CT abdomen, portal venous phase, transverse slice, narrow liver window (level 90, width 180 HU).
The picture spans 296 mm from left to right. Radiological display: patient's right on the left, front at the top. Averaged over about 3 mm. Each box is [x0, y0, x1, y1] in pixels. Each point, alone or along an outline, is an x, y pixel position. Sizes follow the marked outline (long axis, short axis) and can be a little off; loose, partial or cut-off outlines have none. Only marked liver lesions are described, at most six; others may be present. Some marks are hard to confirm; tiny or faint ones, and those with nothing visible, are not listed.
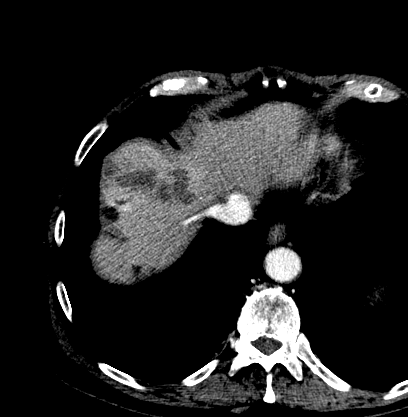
Description: Two marked liver lesions are seen on this slice. (1) Lobulated hypoattenuating, poorly enhancing mass lesion, 5.8 x 2.5 cm overall, mostly in the right hepatic lobe, outline 176,168 182,168 187,172 188,187 193,194 193,198 189,203 183,203 176,200 162,201 147,192 121,186 116,181 116,178 119,176 143,169 151,169 156,173 156,176 158,178 165,179 168,177 170,172. (2) 1.4 x 1.2 cm hypoattenuating lesion in the right liver lobe, subcapsular, outline 105,206 114,207 116,209 118,212 118,217 116,220 107,221 101,216 101,209. Lesion 1 is hypoattenuating to the liver parenchyma by about 35 HU (60 versus 95 HU). Its outline is notched, as when neighboring lesions touch.
Conclusion: Multiple liver lesions in the right lobe, up to 5.8 cm here.